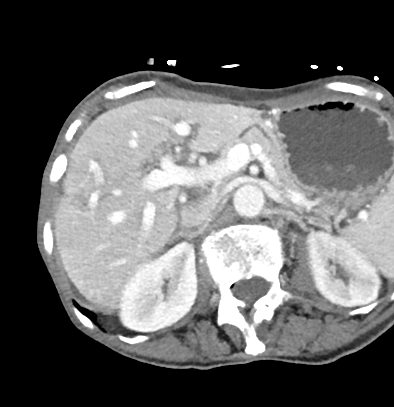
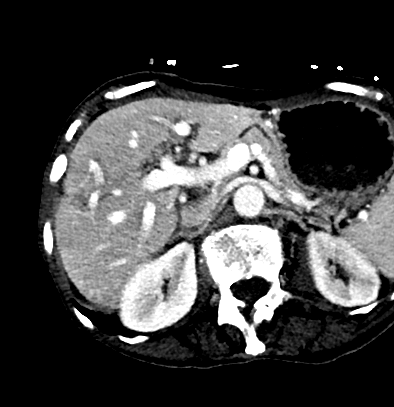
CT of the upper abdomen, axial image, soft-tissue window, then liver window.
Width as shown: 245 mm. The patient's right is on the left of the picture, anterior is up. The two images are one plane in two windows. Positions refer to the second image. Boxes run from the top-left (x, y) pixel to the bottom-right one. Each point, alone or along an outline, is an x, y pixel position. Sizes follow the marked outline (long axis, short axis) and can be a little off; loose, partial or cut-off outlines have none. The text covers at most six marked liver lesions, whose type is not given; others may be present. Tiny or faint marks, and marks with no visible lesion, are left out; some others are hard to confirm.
Description: There is a hypoattenuating focal lesion in the liver, measuring about 1.0 x 0.8 cm. It is hypoattenuating to the liver parenchyma by about 35 HU (105 versus 140 HU). Position: (75, 194) to (87, 207).
Conclusion: Hypoattenuating focal lesion, 1.0 cm, in the liver.